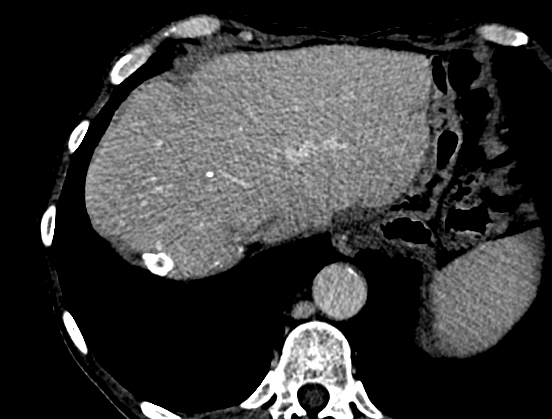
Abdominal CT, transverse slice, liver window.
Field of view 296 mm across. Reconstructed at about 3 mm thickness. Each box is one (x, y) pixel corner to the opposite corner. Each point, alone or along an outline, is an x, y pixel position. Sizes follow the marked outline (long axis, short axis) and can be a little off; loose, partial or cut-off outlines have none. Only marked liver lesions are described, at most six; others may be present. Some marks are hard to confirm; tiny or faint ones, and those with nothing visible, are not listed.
FINDINGS: Hyperattenuating focal lesion in the right hepatic lobe. A markedly hyperattenuating focus of over 300 HU lies within it at (160, 271). Position: (157, 266).
Conclusion: Hyperattenuating focal lesion in the right hepatic lobe on this slice.